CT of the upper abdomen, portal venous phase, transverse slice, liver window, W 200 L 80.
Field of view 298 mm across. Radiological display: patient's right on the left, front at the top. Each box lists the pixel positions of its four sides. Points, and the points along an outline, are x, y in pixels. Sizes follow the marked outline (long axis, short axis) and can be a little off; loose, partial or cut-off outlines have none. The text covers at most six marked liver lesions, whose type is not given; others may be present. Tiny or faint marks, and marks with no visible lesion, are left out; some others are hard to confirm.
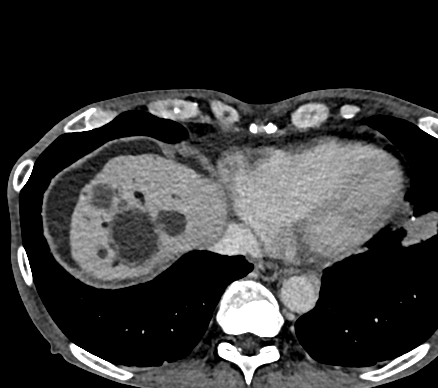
Description: There is a large hypoattenuating lesion mostly in the right hepatic lobe. It is hypoattenuating to the liver parenchyma by about 60 HU (35 versus 95 HU). It is partially enhancing, ranging from about 20 to 75 HU. It could be a cluster of lesions or two adjacent lesions that have merged. It lies at (134, 234).
Conclusion: Large hypoattenuating lesion mostly in the right hepatic lobe.